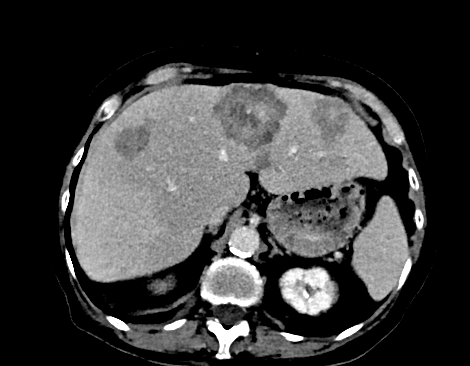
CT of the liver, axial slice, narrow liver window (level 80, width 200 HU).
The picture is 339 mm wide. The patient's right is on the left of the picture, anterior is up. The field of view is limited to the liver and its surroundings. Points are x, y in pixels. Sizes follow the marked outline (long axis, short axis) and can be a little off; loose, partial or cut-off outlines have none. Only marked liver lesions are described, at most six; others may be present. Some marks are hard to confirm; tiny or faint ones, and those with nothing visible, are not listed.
On this image: This slice shows at least three marked liver lesions. (1) Lobulated hypoattenuating lesion in the left liver lobe, 6.5 x 4.9 cm overall, at (249, 114). (2) 3.4 x 2.5 cm ovoid hypoattenuating mass lesion in the left hepatic lobe, at (332, 122). (3) Oval hypoattenuating mass lesion, 3.3 x 2.3 cm, in the liver, at (130, 142). Lesion 1's attenuation is about 70 HU; the adjacent liver is about 105 HU. It could be a cluster of lesions or two adjacent lesions that have merged.
Impression: Multiple liver lesions, up to 6.5 cm here. All are hypoattenuating to the liver.